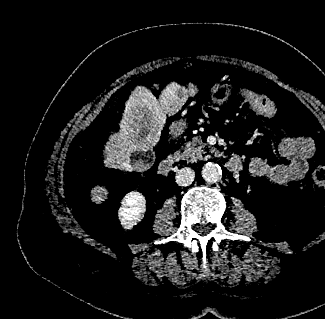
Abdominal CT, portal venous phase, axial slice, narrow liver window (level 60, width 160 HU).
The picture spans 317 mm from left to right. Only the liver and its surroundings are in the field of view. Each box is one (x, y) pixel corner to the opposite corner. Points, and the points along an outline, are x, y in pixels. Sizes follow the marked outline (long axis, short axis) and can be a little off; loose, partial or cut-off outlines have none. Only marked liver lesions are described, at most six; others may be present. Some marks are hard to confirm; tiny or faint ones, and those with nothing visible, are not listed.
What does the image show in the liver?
An oval hypoattenuating mass is seen in the liver; it measures about 42 x 32 mm on this slice.
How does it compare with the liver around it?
Its attenuation is about 65 HU; the adjacent liver is about 85 HU.
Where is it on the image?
Position: (126, 105) to (160, 146).